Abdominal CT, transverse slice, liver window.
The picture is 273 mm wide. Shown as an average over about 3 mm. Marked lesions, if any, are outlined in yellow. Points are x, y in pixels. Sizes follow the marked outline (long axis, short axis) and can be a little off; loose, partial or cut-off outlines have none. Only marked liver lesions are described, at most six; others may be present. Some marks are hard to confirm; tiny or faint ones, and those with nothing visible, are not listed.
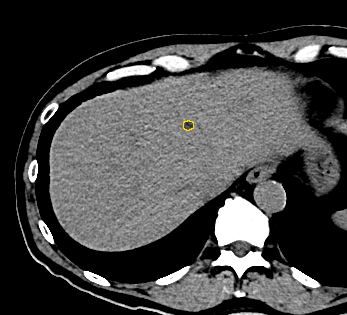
On this image: This slice shows a lesion in the liver, about 8 x 6 mm. It is too small to characterize.
IMPRESSION: Lesion, 8 mm, in the liver.